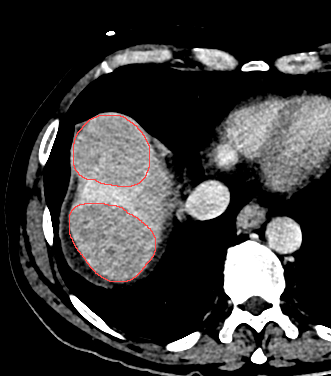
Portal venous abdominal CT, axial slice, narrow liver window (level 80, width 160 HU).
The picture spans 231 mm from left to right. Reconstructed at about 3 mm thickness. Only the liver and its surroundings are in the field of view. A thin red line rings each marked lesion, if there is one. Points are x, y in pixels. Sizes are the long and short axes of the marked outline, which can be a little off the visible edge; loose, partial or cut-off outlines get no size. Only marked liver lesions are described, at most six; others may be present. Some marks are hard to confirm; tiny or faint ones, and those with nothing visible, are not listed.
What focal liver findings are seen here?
This slice shows two marked areas that join into one lesion outside it. (1a) Faintly hypoattenuating part, 64 by 47 mm, in the right hepatic lobe, at (117, 246). (1b) Round almost isoattenuating part, 55 by 50 mm, in the right liver lobe, subcapsular, at (110, 149).
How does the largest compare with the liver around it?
Part 1a's attenuation is about 95 HU; the adjacent liver is about 105 HU.